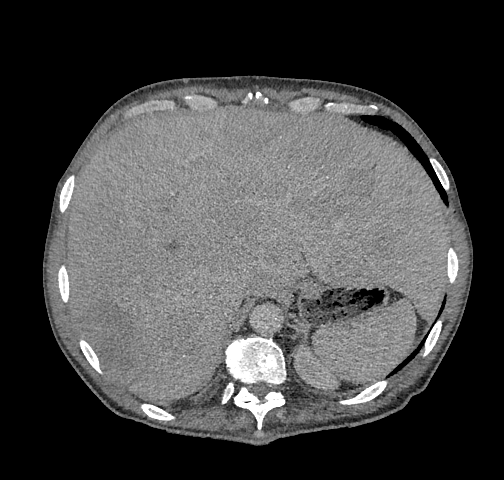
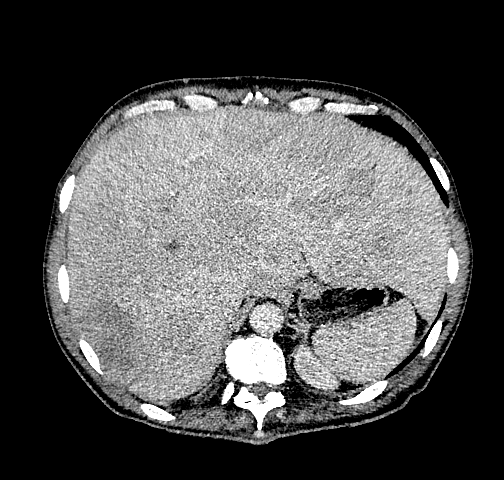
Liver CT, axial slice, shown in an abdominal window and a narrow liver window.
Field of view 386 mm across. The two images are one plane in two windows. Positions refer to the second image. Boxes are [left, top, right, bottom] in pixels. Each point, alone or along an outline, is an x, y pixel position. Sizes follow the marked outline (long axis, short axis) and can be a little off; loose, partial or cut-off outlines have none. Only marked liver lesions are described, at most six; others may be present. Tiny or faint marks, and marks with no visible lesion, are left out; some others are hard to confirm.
Description: At least four marked liver lesions are seen on this slice. (1) 58 by 38 mm faintly hypoattenuating lesion in the right lobe, posteriorly, outline 102,299 107,299 124,306 128,308 131,312 134,327 138,337 139,353 137,361 130,368 122,369 109,365 96,351 84,329 82,322 83,318 91,307. (2) Large lobulated faintly hypoattenuating lesion, in the left lobe, at (352, 202). (3) Hypoattenuating lesion, 11 by 8 mm, in the liver, outline 172,240 175,240 178,246 174,250 170,251 166,249 165,245. (4) 5 mm hypoattenuating lesion in the liver, within [164, 207, 169, 212]. At this size, lesion 4 is too small to characterize. Lesion 1 is hypoattenuating to the liver parenchyma by about 15 HU (45 versus 60 HU).
Conclusion: Multiple liver lesions in both lobes. All are hypoattenuating to the liver.